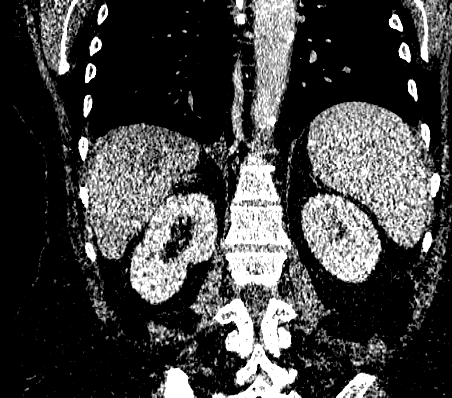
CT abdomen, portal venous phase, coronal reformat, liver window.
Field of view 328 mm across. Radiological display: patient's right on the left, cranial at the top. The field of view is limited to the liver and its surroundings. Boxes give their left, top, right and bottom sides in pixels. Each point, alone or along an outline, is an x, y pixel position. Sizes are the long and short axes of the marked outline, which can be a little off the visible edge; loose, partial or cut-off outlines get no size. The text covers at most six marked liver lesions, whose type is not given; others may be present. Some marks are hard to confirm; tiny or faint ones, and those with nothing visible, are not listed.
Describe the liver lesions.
Hypoattenuating lesion in the right hepatic lobe, subcapsular.
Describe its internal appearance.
It is hypoattenuating to the liver parenchyma by about 30 HU (55 versus 85 HU). It enhances only in part, measuring from about 15 to 110 HU.
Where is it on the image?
Position: (147, 150).